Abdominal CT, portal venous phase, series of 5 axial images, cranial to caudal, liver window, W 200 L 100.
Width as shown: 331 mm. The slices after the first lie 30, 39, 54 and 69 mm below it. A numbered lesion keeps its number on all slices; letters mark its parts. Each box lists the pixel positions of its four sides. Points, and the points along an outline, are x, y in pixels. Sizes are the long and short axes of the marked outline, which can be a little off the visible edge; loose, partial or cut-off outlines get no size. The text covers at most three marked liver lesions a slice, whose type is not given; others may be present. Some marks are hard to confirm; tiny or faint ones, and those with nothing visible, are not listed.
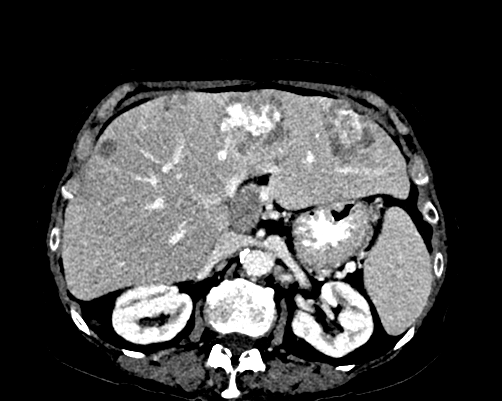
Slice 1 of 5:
This slice shows at least three marked liver lesions. (1) Heterogeneously enhancing mass lesion, 46 by 45 mm, in the left hepatic lobe, within left=223, top=93, right=288, bottom=152. (2) Heterogeneously enhancing mass, in the left liver lobe, at (351, 136). (3) Rounded hypoattenuating lesion, in the right lobe, at (107, 148). This slice passes near its lower end.
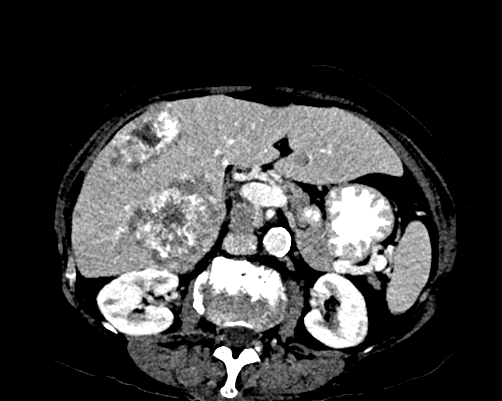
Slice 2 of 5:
There are three marked areas on this slice; they are parts of two liver lesions. (4a) Part with heterogeneous contrast enhancement, 65 by 58 mm, in the liver, subcapsular, within left=128, top=177, right=223, bottom=270. (4b) 51 by 29 mm heterogeneously enhancing part in the liver, within left=111, top=107, right=176, bottom=170. (5) Hypoattenuating lesion, 10 by 8 mm, in the left lobe, within left=295, top=153, right=308, bottom=164. Part 4a's values run from about 75 to 175 HU.
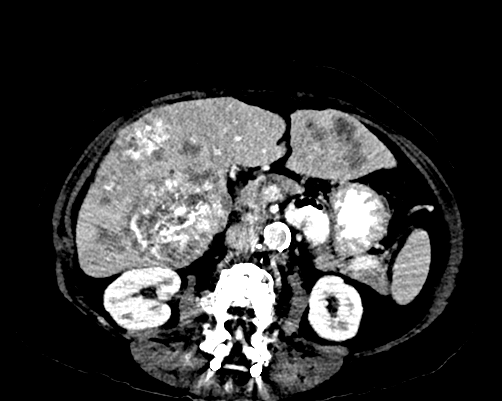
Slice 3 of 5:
There are seven marked areas on this slice; they are parts of two liver lesions. (4a) Part with heterogeneous contrast enhancement, 73 by 53 mm, in the liver, abutting the liver capsule, within left=125, top=169, right=231, bottom=266. (4b) Heterogeneously enhancing part in the liver, at (134, 147). (6) Hypoattenuating mass lesion, 47 by 19 mm overall, in the left hepatic lobe, outline (340, 117) (344, 118) (354, 126) (355, 135) (362, 143) (366, 160) (358, 170) (352, 170) (347, 166) (343, 159) (345, 149) (334, 138) (330, 136) (324, 140) (316, 140) (307, 128) (307, 123) (313, 122) (318, 127) (328, 131) (333, 126) (334, 121). Part 4a's values run from about 75 to 200 HU.
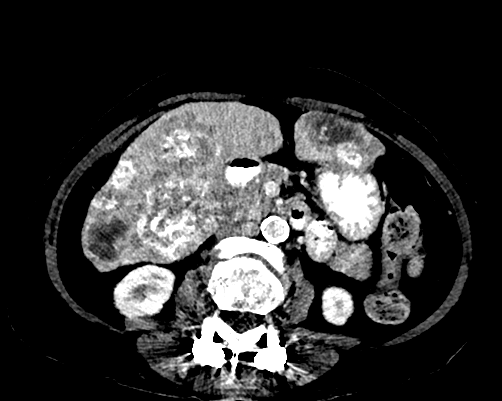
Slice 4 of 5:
This slice shows two marked liver lesions. (4) Large mass lesion with heterogeneous contrast enhancement, mostly in the right hepatic lobe, abutting the liver capsule, at (162, 197). (6) 52 by 29 mm heterogeneously enhancing lesion in the left hepatic lobe, within left=304, top=116, right=377, bottom=169. Lesion 4 ranges from about 55 to 200 HU.
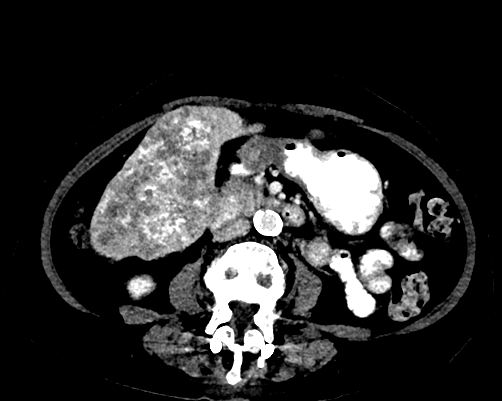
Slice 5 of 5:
(4) There is a large mass lesion with heterogeneous contrast enhancement mostly in the right hepatic lobe, subcapsular. Its values run from about 80 to 175 HU. Position: (165, 194).
Conclusion: Marked liver lesions in both lobes; areas that are separate on one slice join above or below it.